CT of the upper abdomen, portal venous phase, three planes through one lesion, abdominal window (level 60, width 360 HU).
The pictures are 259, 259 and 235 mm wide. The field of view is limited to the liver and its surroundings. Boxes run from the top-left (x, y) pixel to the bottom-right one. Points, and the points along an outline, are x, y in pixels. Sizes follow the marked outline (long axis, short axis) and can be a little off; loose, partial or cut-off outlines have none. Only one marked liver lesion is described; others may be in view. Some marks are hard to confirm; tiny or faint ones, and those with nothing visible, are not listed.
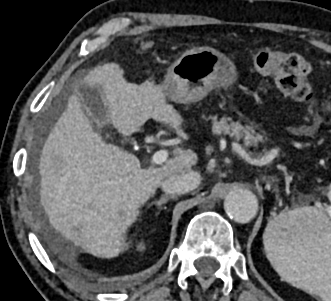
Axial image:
A hypoattenuating lesion is seen in the right lobe; it measures about 15 by 14 mm on this slice. It measures about 80 HU against about 100 HU in the liver around it. Outline: 52,153 60,155 65,161 63,168 58,171 54,171 49,167 49,157.
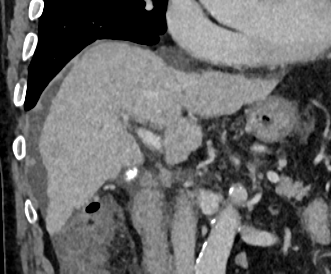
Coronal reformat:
16 by 14 mm. Its edge follows 51,141 58,141 62,143 65,150 63,155 59,156 58,158 54,158 49,154 48,142.
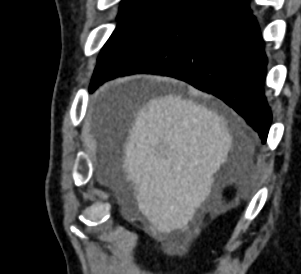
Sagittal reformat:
15 by 15 mm. Its outline runs through 162,140 168,142 171,148 170,155 168,158 162,158 161,156 154,154 153,147 157,142.
Conclusion: The lesion has a longest axial diameter of 15 mm over all slices, spans 15 mm from top to bottom and holds about 1.5 mL.